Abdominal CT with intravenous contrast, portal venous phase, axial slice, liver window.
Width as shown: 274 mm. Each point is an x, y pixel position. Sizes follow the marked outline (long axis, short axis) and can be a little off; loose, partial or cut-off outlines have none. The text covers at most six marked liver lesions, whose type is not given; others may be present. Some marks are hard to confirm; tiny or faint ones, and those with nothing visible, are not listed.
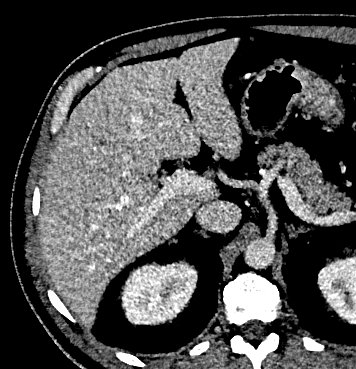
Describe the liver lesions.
This slice shows a hypoattenuating focal lesion in the right hepatic lobe. It is larger on the slices above.
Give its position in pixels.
It lies at (101, 142).